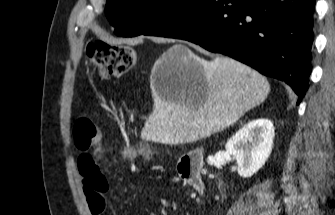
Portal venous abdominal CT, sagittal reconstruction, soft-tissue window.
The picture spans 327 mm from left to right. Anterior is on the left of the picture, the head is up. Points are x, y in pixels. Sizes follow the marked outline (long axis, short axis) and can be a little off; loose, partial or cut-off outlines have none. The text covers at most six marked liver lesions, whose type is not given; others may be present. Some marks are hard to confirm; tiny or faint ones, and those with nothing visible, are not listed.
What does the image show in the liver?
Hypoattenuating mass in the liver, abutting the liver capsule, about 6.6 x 5.2 cm.
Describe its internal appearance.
It measures about 30 HU against about 100 HU in the liver around it.